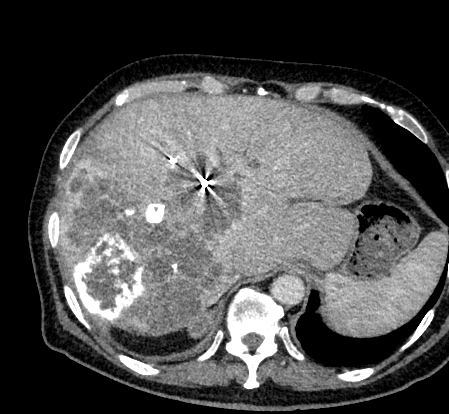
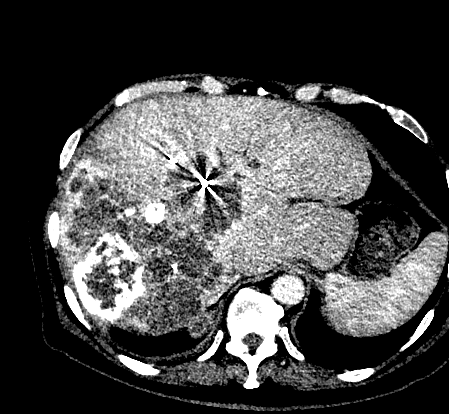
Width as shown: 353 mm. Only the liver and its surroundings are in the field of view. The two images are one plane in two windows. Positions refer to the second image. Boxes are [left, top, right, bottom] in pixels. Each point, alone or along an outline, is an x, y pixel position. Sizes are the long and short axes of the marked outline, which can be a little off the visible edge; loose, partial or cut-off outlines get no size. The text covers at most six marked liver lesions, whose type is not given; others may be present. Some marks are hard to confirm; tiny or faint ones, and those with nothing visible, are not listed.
Liver CT with intravenous contrast, portal venous phase, axial image, soft-tissue window, then liver window.
Description: A lobulated heterogeneous lesion is seen mostly in the right hepatic lobe; it measures about 152 by 148 mm overall on this slice. Its outline is notched, as when neighboring lesions touch. It contains markedly hyperattenuating material (over 500 HU) at (93, 306). Its bounding box is [67, 156, 241, 334].
Conclusion: Lobulated heterogeneous lesion mostly in the right hepatic lobe, up to 15.2 cm here.